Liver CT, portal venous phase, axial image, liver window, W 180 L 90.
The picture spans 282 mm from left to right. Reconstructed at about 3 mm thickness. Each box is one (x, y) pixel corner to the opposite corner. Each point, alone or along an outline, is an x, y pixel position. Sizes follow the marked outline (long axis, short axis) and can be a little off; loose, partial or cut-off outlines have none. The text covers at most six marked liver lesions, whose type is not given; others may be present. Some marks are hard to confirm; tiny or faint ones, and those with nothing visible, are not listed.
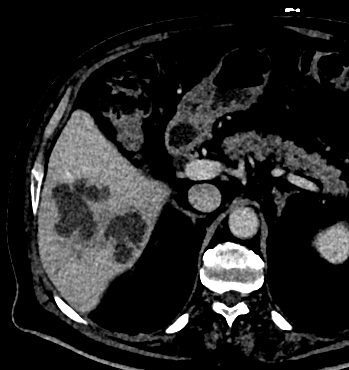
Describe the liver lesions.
There is a large lobulated hypoattenuating mass lesion in the right hepatic lobe.
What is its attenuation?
It is hypoattenuating to the liver parenchyma by about 55 HU (40 versus 95 HU). It is partially enhancing, ranging from about 20 to 85 HU. Its outline is notched, as when neighboring lesions touch.
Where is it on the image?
It lies at (84, 221).